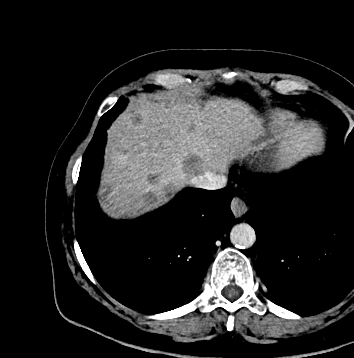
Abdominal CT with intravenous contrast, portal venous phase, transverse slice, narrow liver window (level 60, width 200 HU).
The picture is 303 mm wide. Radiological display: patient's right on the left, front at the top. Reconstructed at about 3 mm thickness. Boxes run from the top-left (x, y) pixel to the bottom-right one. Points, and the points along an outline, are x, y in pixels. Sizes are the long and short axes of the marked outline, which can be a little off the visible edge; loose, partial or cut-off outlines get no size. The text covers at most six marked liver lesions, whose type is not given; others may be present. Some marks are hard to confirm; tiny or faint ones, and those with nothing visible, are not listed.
FINDINGS: This slice shows six marked liver lesions. (1) 2.0 x 1.9 cm rounded hypoattenuating, poorly enhancing focal lesion in the liver, within (182, 154) to (203, 175). (2) 1.2 x 1.0 cm hypoattenuating focal lesion in the right hepatic lobe, within (144, 192) to (156, 202). (3) 1.0 x 1.0 cm rounded hypoattenuating, poorly enhancing lesion in the liver, subcapsular, within (164, 184) to (174, 195). (4) Rounded hypoattenuating lesion, 1.0 x 0.9 cm, in the liver, within (131, 114) to (141, 123). (5) Rounded hypoattenuating, poorly enhancing lesion, 1.0 x 0.9 cm, in the liver, within (148, 174) to (158, 183). (6) Hypoattenuating lesion, 0.6 cm, in the left hepatic lobe, within (189, 124) to (194, 130). Lesion 6 is too small to characterize. Lesion 1 measures about 60 HU against about 90 HU in the liver around it.
Impression: Multiple liver lesions in both lobes, up to 2.0 cm here. All are hypoattenuating to the liver.